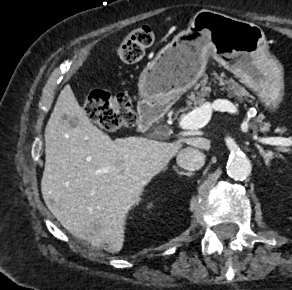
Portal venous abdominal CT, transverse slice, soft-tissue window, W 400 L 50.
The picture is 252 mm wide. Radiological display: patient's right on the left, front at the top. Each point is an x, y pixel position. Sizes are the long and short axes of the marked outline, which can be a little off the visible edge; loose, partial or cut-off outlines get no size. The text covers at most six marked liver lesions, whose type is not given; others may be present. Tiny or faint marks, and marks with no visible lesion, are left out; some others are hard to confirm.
{"findings": "This slice shows five marked liver lesions. (1) Hypoattenuating lesion in the right lobe, toward the back, at (93, 230). (2) 17 x 11 mm hypoattenuating, poorly enhancing lesion in the right hepatic lobe, at (73, 121). (3) Hypoattenuating, poorly enhancing lesion, in the right liver lobe, posteriorly, subcapsular, at (105, 244). (4) 7 mm hypoattenuating focal lesion in the right liver lobe, at (119, 163). (5) 6 mm hypoattenuating lesion in the right hepatic lobe, toward the back, at (51, 201). Lesion 4 is too small to characterize.", "appearance": "Lesion 1's attenuation is about 80 HU; the adjacent liver is about 105 HU.", "impression": "Five liver lesions in the right lobe on this slice. All are hypoattenuating to the liver."}